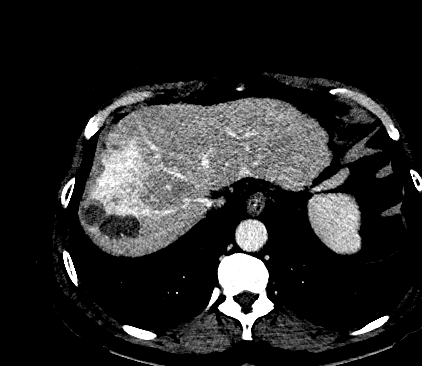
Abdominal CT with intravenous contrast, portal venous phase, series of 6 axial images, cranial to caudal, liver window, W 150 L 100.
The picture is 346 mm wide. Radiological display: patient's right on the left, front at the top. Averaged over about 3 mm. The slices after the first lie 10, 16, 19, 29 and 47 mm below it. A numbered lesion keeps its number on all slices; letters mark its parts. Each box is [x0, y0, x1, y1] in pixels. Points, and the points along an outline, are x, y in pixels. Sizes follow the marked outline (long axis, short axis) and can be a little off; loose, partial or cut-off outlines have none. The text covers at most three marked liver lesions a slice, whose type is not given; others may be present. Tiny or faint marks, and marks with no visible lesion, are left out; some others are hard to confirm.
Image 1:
(1) There is a lobulated hypoattenuating, poorly enhancing mass in the liver, measuring about 5.2 x 2.1 cm overall. It measures about 50 HU against about 110 HU in the liver around it. Its outline is notched, as when neighboring lesions touch. Position: [80, 200, 139, 239].
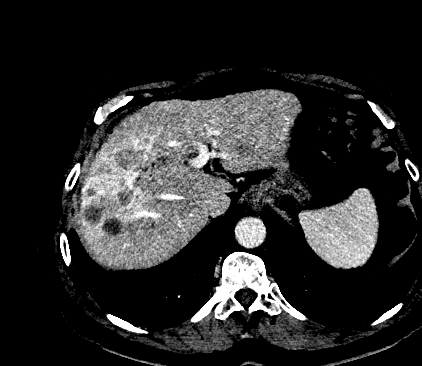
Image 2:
There are six marked areas on this slice; they are parts of five liver lesions. (2) Hypoattenuating lesion, 2.0 x 1.6 cm, in the liver, within [115, 149, 138, 168]. (1a) Hypoattenuating, poorly enhancing part, in the liver, at (112, 226). (1b) Hypoattenuating part, 1.6 x 1.5 cm, in the liver, within [83, 205, 101, 222]. Lesion 2's attenuation is about 100 HU; the adjacent liver is about 125 HU.
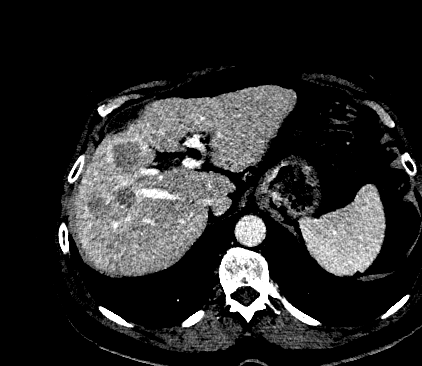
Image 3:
Three marked liver lesions are seen on this slice. (2) Hypoattenuating lesion, 2.6 x 2.4 cm, in the liver, within [113, 142, 140, 172]. (3) 1.6 x 1.5 cm rounded hypoattenuating lesion in the liver, within [115, 188, 134, 206]. (1) Hypoattenuating lesion in the liver, at (95, 203). This slice passes near its lower end. Lesion 2 is hypoattenuating to the liver parenchyma by about 30 HU (90 versus 120 HU).
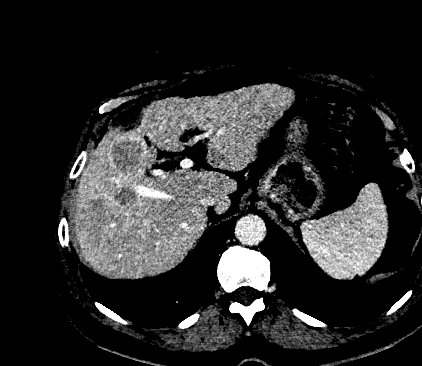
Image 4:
Three marked liver lesions are seen on this slice. (2) 2.6 x 2.6 cm rounded hypoattenuating focal lesion in the liver, within [112, 141, 141, 171]. (3) 1.6 x 1.3 cm rounded hypoattenuating focal lesion in the liver, within [116, 188, 134, 204]. (1) Hypoattenuating lesion in the liver, at (95, 203). This slice passes near its lower end. Lesion 2's attenuation is about 90 HU; the adjacent liver is about 115 HU.
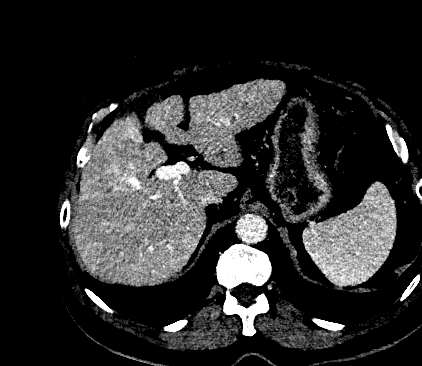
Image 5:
(4) There is a hypoattenuating lesion in the liver, measuring about 0.5 cm. It is too small to characterize. Location on the image: [218, 152, 223, 156].
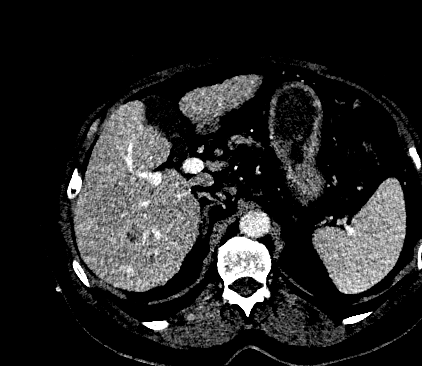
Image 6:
(5) This slice shows a round hypoattenuating lesion in the liver, about 1.4 x 1.3 cm. It measures about 80 HU against about 105 HU in the liver around it. Location on the image: [126, 225, 142, 241].
IMPRESSION: Seven liver lesions are marked in the scan.